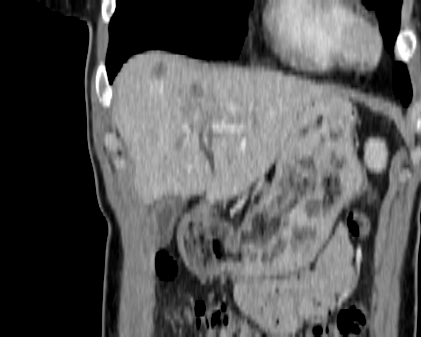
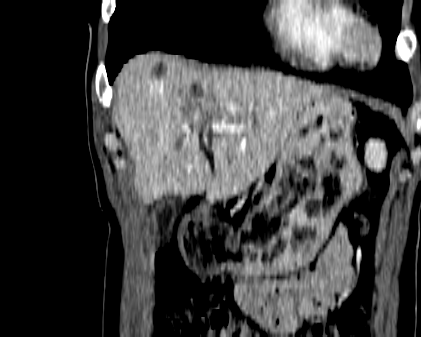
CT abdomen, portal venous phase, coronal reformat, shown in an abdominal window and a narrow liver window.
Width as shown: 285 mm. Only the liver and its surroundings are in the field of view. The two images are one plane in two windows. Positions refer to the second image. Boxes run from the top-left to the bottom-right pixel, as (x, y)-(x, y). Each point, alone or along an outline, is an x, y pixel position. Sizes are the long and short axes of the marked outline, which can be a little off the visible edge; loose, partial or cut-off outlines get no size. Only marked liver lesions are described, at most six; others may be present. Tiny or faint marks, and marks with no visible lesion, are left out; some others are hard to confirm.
Description: Two focal liver lesions are marked on this plane. (1) Lobulated slightly hypoattenuating focal lesion, in the liver, at (197, 100). (2) Poorly enhancing, hypoattenuating focal lesion, 13 by 9 mm, in the liver, outline (155, 62) (164, 62) (165, 70) (164, 74) (161, 75) (161, 79) (155, 79) (155, 75) (152, 74) (152, 67) (155, 66). Lesion 1's attenuation is about 90 HU; the adjacent liver is about 105 HU. It could be a cluster of lesions or two adjacent lesions that have merged.
Summary: Two liver lesions on this plane.